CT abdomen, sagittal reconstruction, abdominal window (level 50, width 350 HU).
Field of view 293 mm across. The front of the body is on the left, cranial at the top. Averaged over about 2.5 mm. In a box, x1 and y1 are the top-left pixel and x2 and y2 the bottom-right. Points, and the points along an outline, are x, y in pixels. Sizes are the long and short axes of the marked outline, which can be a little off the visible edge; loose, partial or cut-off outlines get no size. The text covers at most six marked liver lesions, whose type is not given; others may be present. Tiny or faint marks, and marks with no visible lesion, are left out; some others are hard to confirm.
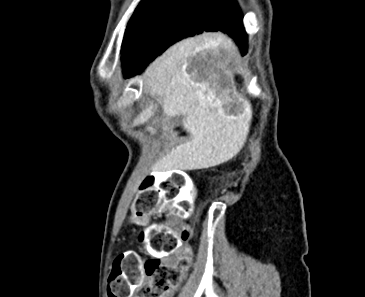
- Findings: Lobulated hypoattenuating mass in the right hepatic lobe, about 62 by 39 mm overall.
- Appearance: It is hypoattenuating to the liver parenchyma by about 70 HU (65 versus 135 HU). Its attenuation is heterogeneous, from about 40 to 105 HU. It could be a cluster of lesions or two adjacent lesions that have merged.
- Position: Its edge follows 223,44 227,45 232,50 235,62 232,77 235,90 244,103 244,110 238,115 227,114 222,107 221,102 215,97 207,85 203,82 195,81 190,77 186,70 189,59 197,52 213,49.
- Impression: Lobulated hypoattenuating mass, 6.2 cm, in the right hepatic lobe.